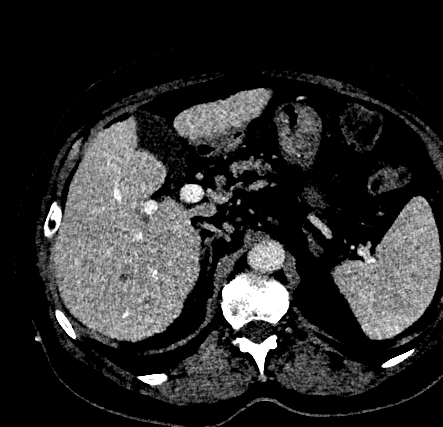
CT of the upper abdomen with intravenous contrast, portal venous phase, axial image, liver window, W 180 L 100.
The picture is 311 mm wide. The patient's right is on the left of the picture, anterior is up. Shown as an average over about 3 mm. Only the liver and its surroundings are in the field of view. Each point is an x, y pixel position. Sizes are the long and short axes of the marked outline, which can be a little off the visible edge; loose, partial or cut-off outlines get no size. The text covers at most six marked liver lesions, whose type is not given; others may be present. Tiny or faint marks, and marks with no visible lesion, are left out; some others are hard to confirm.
FINDINGS: There is a hypoattenuating lesion in the right lobe, toward the back. It measures about 90 HU against about 110 HU in the liver around it. It lies at (126, 272).
Impression: Hypoattenuating lesion in the right lobe.